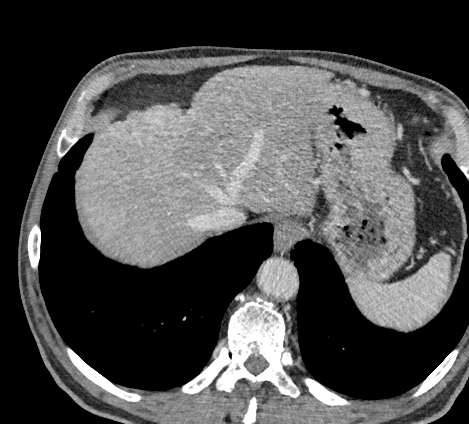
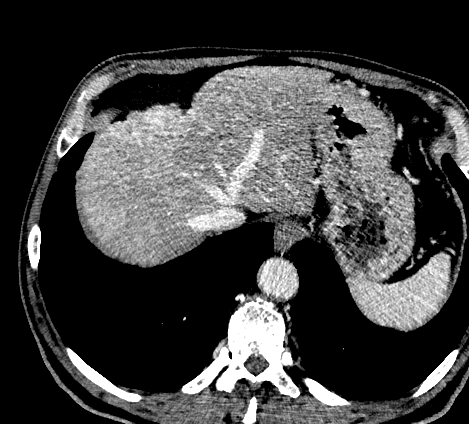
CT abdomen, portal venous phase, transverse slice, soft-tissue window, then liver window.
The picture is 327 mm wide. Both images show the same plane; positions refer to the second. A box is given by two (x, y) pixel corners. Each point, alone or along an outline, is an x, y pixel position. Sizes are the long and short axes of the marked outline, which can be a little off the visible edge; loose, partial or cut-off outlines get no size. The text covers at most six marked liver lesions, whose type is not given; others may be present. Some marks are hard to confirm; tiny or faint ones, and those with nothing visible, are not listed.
One marked liver lesion appears as two separate parts on this slice. (1a) Faintly hypoattenuating part in the liver, at (194, 154). (1b) Part, in the liver, at (146, 129). Part 1a measures about 80 HU against about 95 HU in the liver around it.